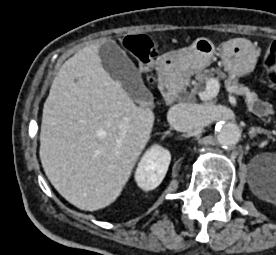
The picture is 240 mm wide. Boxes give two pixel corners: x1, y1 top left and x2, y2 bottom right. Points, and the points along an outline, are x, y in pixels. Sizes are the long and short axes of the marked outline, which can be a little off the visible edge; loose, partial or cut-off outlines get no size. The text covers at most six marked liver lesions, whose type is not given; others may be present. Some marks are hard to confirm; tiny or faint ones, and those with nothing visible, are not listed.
Abdominal CT, portal venous phase, axial slice, soft-tissue window, W 350 L 50.
{"findings": "Hypoattenuating focal lesion in the right hepatic lobe, toward the front, about 0.5 cm. At this size it is too small to characterize.", "position": "It lies within x1=73 y1=78 x2=78 y2=82.", "impression": "Hypoattenuating focal lesion in the right hepatic lobe, 5 mm on this slice."}